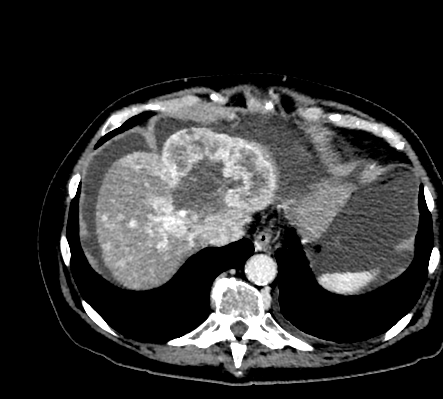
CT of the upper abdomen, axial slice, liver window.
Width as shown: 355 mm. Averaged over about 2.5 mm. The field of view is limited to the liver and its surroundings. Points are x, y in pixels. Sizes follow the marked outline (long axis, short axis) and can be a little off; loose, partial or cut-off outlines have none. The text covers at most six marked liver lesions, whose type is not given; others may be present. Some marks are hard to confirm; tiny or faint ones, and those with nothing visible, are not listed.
{"findings": "This slice shows two marked areas that join into one lesion outside it. (1a) Large heterogeneous part, mainly in the left lobe, at (212, 173). (1b) Hypoattenuating part in the liver, subcapsular, at (198, 241).", "appearance": "Part 1a is heterogeneous, ranging from about 20 to 120 HU. It could be a cluster of lesions or two adjacent lesions that have merged."}